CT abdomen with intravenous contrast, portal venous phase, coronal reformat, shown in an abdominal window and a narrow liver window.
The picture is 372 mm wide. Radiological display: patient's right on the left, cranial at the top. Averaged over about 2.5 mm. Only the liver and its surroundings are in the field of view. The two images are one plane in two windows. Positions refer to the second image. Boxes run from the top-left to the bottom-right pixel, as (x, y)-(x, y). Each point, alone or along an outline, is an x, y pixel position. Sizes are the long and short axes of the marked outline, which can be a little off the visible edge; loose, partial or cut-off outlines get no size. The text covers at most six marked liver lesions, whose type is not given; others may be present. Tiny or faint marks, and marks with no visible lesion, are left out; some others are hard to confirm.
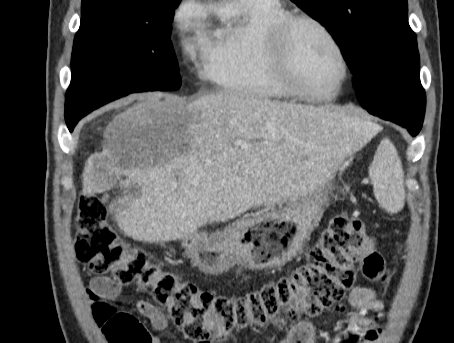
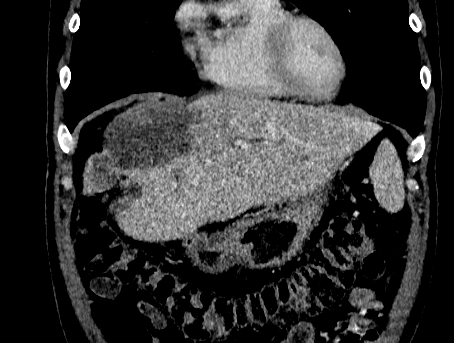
FINDINGS: One marked liver lesion appears as two separate parts on this plane. (1a) 110 by 57 mm hypoattenuating, poorly enhancing part mainly in the right lobe, outline (150, 95) (183, 100) (190, 107) (200, 111) (200, 120) (190, 132) (190, 147) (185, 153) (172, 157) (160, 165) (148, 168) (127, 168) (120, 171) (117, 181) (109, 188) (101, 190) (91, 188) (85, 176) (86, 167) (92, 157) (105, 153) (106, 139) (113, 123). (1b) Hypoattenuating, poorly enhancing part in the right hepatic lobe, at (133, 190). Part 1a is hypoattenuating to the liver parenchyma by about 45 HU (50 versus 95 HU).